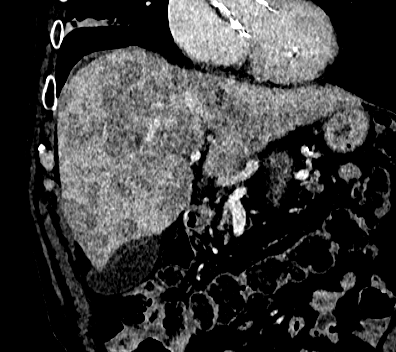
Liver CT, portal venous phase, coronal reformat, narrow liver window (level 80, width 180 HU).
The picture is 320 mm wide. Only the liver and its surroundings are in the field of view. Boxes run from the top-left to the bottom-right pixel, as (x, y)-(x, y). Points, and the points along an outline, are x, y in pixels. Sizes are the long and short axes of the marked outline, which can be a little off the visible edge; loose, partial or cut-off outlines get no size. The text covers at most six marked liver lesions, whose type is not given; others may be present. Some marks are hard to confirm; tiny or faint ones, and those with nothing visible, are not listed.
{"findings": "This plane shows at least nine marked areas that join into one lesion outside it. (1a) Large hypoattenuating part, in the left lobe, at (233, 116). (1b) Large hypoattenuating part, mainly in the right lobe, at (123, 134). (1c) Large hypoattenuating part in the right hepatic lobe, at (95, 236). (1d) Lobulated hypoattenuating part in the liver, 5.5 x 2.8 cm overall, outline (179, 111) (185, 111) (192, 116) (192, 129) (197, 135) (198, 140) (188, 150) (183, 151) (182, 154) (166, 154) (161, 162) (156, 165) (147, 166) (140, 157) (141, 151) (146, 150) (155, 144) (159, 132) (163, 127) (172, 123) (173, 115). (1e) 3.1 x 1.8 cm ovoid hypoattenuating part in the liver, abutting the liver capsule, outline (181, 183) (185, 184) (188, 189) (188, 199) (182, 205) (175, 217) (172, 219) (160, 208) (169, 189) (175, 184). (1f) Slightly hypoattenuating part mostly in the right hepatic lobe, at (125, 189).", "appearance": "Part 1a measures about 70 HU against about 90 HU in the liver around it. It may consist of adjoining lesions."}